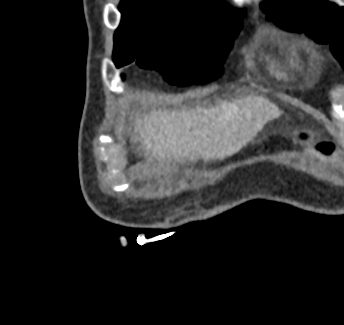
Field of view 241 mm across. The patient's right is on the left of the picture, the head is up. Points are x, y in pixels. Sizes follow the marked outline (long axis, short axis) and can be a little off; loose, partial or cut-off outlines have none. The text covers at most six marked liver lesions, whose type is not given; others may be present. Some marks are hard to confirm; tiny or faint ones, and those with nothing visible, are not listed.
Portal venous CT of the liver, coronal reformatted image, soft-tissue window.
This plane shows an ovoid hyperattenuating focal lesion in the left lobe, about 1.4 x 0.9 cm. It is hyperattenuating to the liver parenchyma by about 30 HU (125 versus 95 HU). It lies at (230, 115).